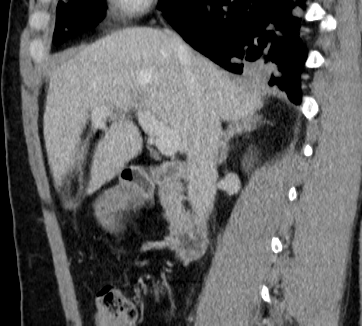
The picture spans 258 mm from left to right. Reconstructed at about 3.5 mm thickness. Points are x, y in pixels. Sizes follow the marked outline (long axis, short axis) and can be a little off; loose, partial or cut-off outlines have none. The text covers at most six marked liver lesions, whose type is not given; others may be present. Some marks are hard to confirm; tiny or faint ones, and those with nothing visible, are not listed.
CT abdomen, sagittal reformat, abdominal window (level 50, width 350 HU).
This plane shows a hypoattenuating focal lesion in the liver, about 0.9 cm. At this size it is too small to characterize. Location on the image: (137, 97).